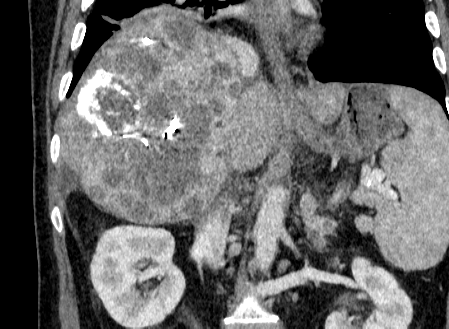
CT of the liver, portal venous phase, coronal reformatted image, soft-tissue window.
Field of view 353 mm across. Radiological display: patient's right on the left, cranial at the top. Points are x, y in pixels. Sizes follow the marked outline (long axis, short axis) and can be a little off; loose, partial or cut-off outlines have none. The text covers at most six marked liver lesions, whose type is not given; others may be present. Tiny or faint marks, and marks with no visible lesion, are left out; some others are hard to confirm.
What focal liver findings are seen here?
This plane shows a large lobulated heterogeneous lesion mostly in the right hepatic lobe, abutting the liver capsule.
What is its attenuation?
It is heterogeneous, ranging from about 30 to 235 HU. Its outline is notched, as when neighboring lesions touch. A markedly hyperattenuating focus of over 500 HU lies within it.
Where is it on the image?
It lies at (139, 132).